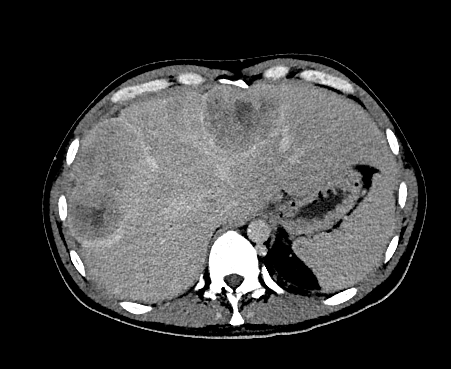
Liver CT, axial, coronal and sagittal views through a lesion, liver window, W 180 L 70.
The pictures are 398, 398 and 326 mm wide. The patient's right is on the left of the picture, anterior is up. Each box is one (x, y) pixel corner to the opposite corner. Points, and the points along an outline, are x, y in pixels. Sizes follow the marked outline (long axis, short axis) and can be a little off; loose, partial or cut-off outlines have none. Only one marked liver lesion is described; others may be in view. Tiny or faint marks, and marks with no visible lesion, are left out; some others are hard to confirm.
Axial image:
A hypoattenuating lesion is seen in the left liver lobe; it measures about 66 by 57 mm on this slice. It measures about 65 HU against about 85 HU in the liver around it. Its bounding box is (204, 89) to (276, 151).
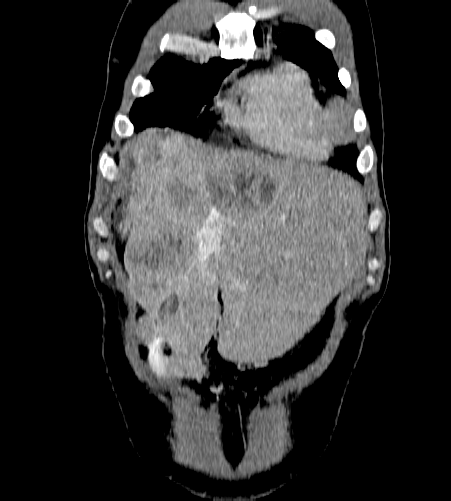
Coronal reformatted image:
64 by 58 mm. Position: (206, 152) to (276, 219).
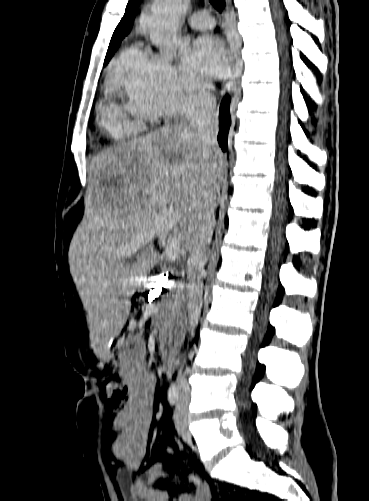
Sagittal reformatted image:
65 by 60 mm. Location on the image: (89, 147) to (151, 219).
Summary: The lesion has a longest axial diameter of 66 mm over all slices, spans 64 mm from top to bottom and holds about 120 mL.